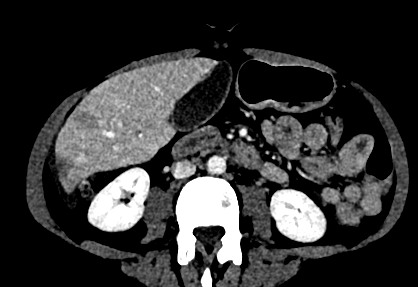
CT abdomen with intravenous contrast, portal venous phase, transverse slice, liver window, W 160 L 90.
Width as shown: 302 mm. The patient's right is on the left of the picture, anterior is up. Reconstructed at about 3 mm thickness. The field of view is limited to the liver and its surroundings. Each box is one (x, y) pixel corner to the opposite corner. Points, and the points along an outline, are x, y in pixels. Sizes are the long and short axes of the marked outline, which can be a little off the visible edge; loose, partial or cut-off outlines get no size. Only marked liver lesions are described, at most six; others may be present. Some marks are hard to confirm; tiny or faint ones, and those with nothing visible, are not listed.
- Findings: Two focal liver lesions are marked on this slice. (1) Oval hypoattenuating focal lesion, 1.4 x 0.9 cm, in the right lobe, outline 78,112 86,112 92,117 92,121 87,124 76,121 74,117. (2) Hypoattenuating lesion, in the right lobe, at (63, 165).
- Appearance: Lesion 1 measures about 80 HU against about 100 HU in the liver around it.
- Impression: Multiple liver lesions in the right lobe.